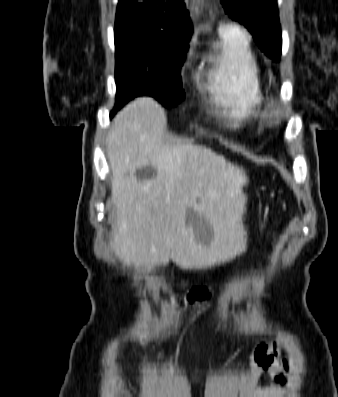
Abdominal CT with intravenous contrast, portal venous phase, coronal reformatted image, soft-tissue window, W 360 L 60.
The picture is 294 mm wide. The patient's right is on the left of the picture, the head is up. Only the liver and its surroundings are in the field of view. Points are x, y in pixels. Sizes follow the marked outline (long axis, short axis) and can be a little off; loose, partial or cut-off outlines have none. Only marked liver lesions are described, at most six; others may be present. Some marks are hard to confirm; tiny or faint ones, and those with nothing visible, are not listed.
FINDINGS: Four marked liver lesions are seen on this plane. (1) Lobulated hypoattenuating, poorly enhancing lesion mainly in the left lobe, 38 by 18 mm overall, at (203, 231). (2) 19 by 15 mm hypoattenuating focal lesion in the liver, at (145, 172). (3) Hypoattenuating, poorly enhancing lesion in the liver, at (142, 267). (4) 6 by 4 mm hypoattenuating focal lesion in the left hepatic lobe, at (198, 198). Lesion 4 is too small to characterize. Lesion 1 is hypoattenuating to the liver parenchyma by about 60 HU (45 versus 105 HU). Its outline is notched, as when neighboring lesions touch. Its margin is well defined.
Conclusion: Multiple liver lesions, up to 3.8 cm here. All are hypoattenuating to the liver.